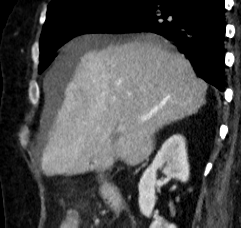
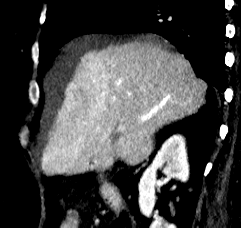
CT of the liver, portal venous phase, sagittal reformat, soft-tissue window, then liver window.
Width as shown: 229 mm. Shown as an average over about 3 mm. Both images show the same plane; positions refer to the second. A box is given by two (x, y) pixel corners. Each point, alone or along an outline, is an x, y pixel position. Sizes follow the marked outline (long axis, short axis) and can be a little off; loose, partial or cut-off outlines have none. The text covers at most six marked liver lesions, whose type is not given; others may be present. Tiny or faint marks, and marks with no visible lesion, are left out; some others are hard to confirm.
Large lobulated faintly hyperattenuating lesion in the liver. It is hyperattenuating to the liver parenchyma by about 10 HU (95 versus 85 HU). It may consist of adjoining lesions. It lies at (80, 112).